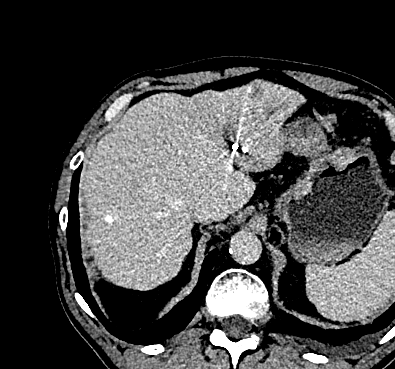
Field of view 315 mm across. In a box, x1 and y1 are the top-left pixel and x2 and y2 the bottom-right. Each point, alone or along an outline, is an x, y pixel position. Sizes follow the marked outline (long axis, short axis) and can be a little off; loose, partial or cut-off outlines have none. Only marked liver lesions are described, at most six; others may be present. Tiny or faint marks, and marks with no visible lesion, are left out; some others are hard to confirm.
CT abdomen, axial image, narrow liver window (level 50, width 160 HU).
Hypoattenuating focal lesion in the left lobe. Its attenuation is about 55 HU; the adjacent liver is about 75 HU. Location on the image: (255, 91).